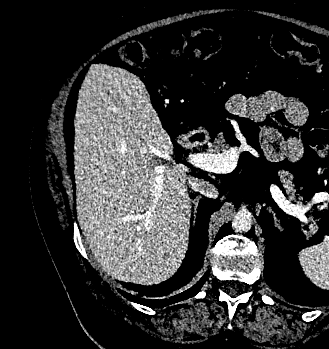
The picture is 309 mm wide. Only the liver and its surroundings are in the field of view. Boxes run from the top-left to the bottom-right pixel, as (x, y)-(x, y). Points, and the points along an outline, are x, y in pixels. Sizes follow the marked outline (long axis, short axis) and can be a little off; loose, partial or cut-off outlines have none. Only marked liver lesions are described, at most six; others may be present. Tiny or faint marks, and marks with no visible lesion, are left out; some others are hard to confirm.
Abdominal CT, portal venous phase, axial slice, liver window.
No focal liver lesion is marked on this slice. Liver attenuation is about 100 HU.